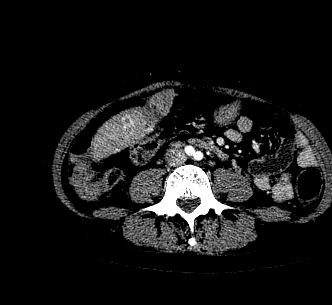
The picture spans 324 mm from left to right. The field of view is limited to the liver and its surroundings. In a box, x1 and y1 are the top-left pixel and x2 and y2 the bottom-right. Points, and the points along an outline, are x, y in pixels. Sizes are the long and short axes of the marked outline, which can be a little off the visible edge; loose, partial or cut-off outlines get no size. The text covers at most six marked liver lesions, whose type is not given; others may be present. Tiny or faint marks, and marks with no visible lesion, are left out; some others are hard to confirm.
Liver CT, axial slice, narrow liver window (level 80, width 160 HU).
Description: This slice shows two marked liver lesions. (1) Hypoattenuating mass, in the liver, at (158, 106). (2) 7 mm nearly isoattenuating focal lesion in the right hepatic lobe, within x1=124 y1=117 x2=129 y2=123. At this size, lesion 2 is too small to characterize. Lesion 1 measures about 60 HU against about 85 HU in the liver around it.
IMPRESSION: Multiple liver lesions.